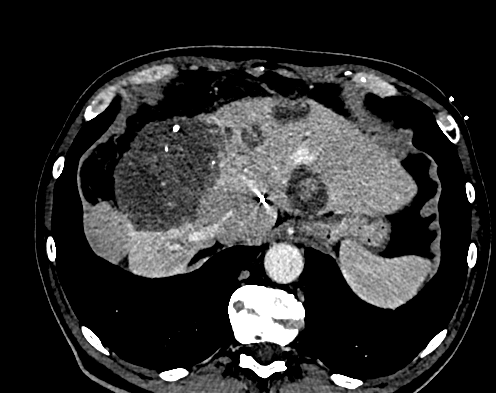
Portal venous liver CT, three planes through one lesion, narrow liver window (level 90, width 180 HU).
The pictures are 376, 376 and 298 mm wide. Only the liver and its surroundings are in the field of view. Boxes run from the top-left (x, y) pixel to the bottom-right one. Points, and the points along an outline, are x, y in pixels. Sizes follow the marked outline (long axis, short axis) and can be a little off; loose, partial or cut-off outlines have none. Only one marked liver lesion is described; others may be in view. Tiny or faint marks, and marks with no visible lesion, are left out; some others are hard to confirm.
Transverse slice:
This slice shows a hypoattenuating lesion in the left lobe, subcapsular. It is hypoattenuating to the liver parenchyma by about 55 HU (50 versus 105 HU). It enhances only in part, measuring from about 20 to 80 HU. It is well circumscribed. Position: (293, 107).
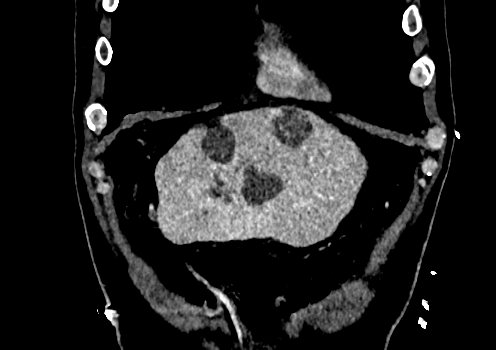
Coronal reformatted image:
31 by 29 mm. Outline: 288,108 304,113 311,124 310,134 302,141 302,143 298,147 290,147 289,145 280,142 274,131 274,117 279,115 282,111 287,110.
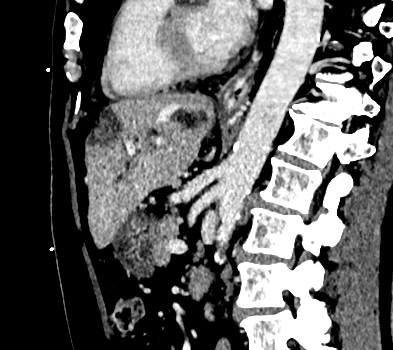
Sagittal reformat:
32 by 23 mm. Its edge follows 107,108 110,108 120,117 122,121 122,130 116,142 112,145 109,145 108,147 91,145 88,143 88,136 92,127 92,123 95,117.
IMPRESSION: Hypoattenuating lesion in the left lobe.